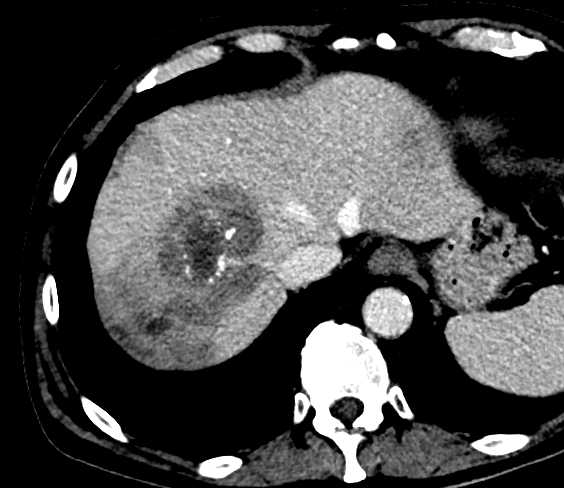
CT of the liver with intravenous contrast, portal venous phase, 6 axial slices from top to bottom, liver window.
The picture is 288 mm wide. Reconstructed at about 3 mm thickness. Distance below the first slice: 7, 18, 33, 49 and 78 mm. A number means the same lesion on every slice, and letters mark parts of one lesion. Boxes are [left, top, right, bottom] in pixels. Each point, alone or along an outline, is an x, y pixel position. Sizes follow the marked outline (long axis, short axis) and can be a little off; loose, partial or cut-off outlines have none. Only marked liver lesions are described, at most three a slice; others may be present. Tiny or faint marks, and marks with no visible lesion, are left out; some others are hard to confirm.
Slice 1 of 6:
(1) A large hypoattenuating lesion is seen mainly in the right lobe. Its attenuation is about 65 HU; the adjacent liver is about 100 HU. It enhances only in part, measuring from about 35 to 90 HU. Position: (206, 254).
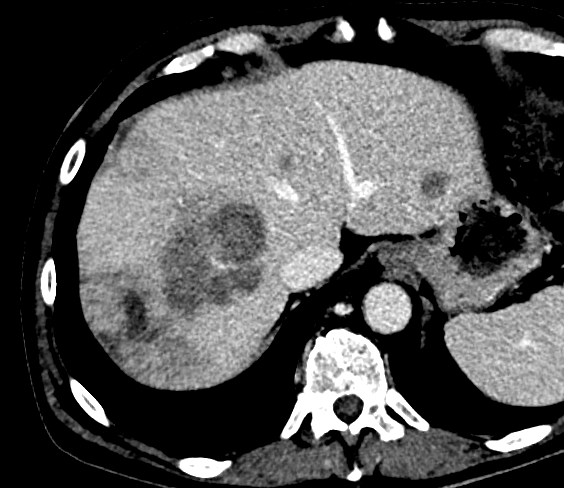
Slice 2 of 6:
This slice shows four marked areas, which belong to three liver lesions. (1a) Oval hypoattenuating part, 6.9 x 5.3 cm, mostly in the right hepatic lobe, within [161, 200, 267, 317]. (1b) Hypoattenuating part, in the right liver lobe, posteriorly, at (138, 328). (2) 1.7 x 1.4 cm hypoattenuating lesion in the left lobe, within [420, 171, 450, 198]. Part 1a's attenuation is about 65 HU; the adjacent liver is about 100 HU.
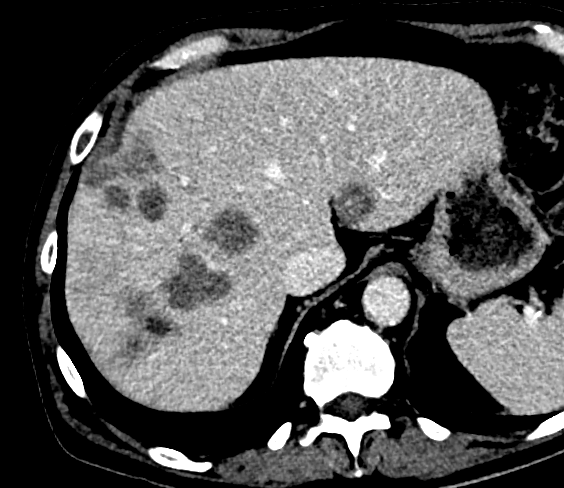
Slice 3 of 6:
This slice shows six marked areas, which belong to three liver lesions. (3a) Lobulated hypoattenuating part, in the right hepatic lobe, anteriorly, at (137, 160). It is larger on the slices below. (1a) 3.5 x 2.9 cm poorly enhancing, hypoattenuating part in the right lobe, within [162, 253, 230, 310]. (1b) Hypoattenuating part, 3.6 x 2.2 cm overall, in the right hepatic lobe, posteriorly, outline 133,291 146,294 150,308 170,320 175,327 175,332 152,341 136,359 130,361 122,355 122,347 126,338 136,330 136,325 128,315 125,307 126,297. Part 3a's attenuation is about 70 HU; the adjacent liver is about 105 HU. It may consist of adjoining lesions.
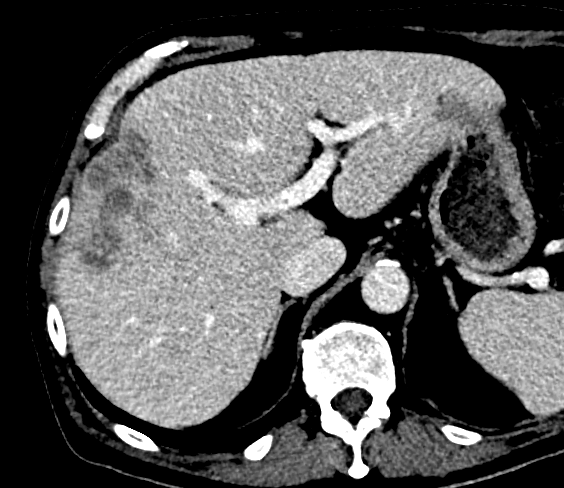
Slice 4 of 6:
This slice shows at least two marked liver lesions. (3) Large hypoattenuating mass, in the right liver lobe, at (130, 157). This slice passes near its upper end. (4) Hypoattenuating lesion, 2.0 x 1.6 cm, in the left lobe, within [434, 93, 472, 123]. Lesion 3's attenuation is about 70 HU; the adjacent liver is about 100 HU. It could be a cluster of lesions or two adjacent lesions that have merged.
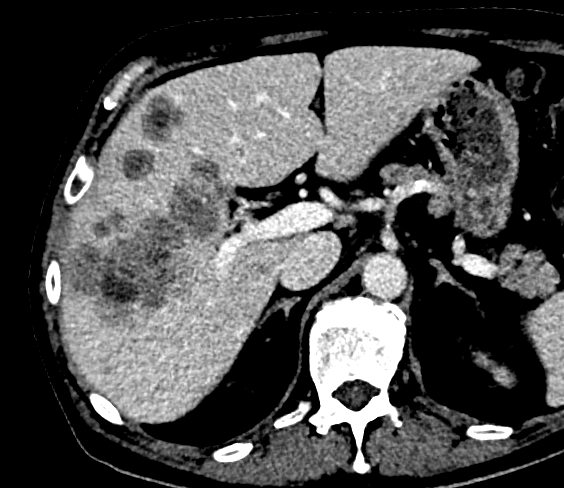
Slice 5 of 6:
There are three marked areas on this slice; they are parts of two liver lesions. (3a) Hypoattenuating part, 9.9 x 5.5 cm overall, in the right lobe, outline 204,159 216,164 219,179 231,189 218,206 214,231 203,238 188,239 180,247 182,284 164,305 142,311 129,324 107,324 95,305 69,285 66,268 70,252 93,240 94,223 111,211 127,216 165,212 175,187. (5) 2.4 x 2.0 cm round hypoattenuating, poorly enhancing lesion in the right lobe, anteriorly, within [142, 96, 182, 140]. (3b) 1.8 x 1.6 cm round poorly enhancing, hypoattenuating part in the right lobe, toward the front, within [121, 149, 153, 179]. Part 3a's attenuation is about 65 HU; the adjacent liver is about 105 HU. It is partially enhancing, ranging from about 35 to 95 HU.
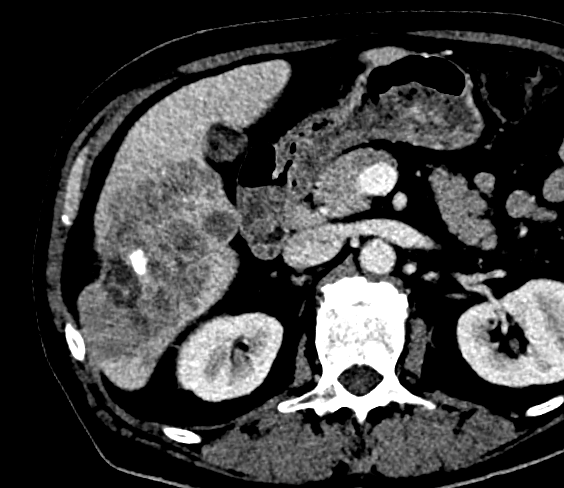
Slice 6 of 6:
(3) This slice shows a hypoattenuating lesion in the right hepatic lobe, subcapsular, about 11.2 x 6.3 cm. It is hypoattenuating to the liver parenchyma by about 30 HU (70 versus 100 HU). Its attenuation is heterogeneous, from about 35 to 100 HU. It lies within [79, 161, 236, 364].
IMPRESSION: These slices show seven marked liver lesions in both lobes. The largest spans 88 mm transverse, 124 mm anteroposterior and 99 mm craniocaudal, volume about 270 mL.